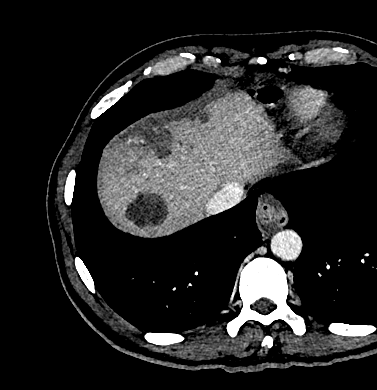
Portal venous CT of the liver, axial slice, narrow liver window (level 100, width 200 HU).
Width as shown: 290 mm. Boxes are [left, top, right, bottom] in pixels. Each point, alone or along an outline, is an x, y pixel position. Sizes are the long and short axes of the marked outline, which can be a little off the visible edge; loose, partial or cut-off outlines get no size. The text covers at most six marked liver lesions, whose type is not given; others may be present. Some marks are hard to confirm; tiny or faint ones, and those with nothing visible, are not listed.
There are four marked areas on this slice; they are parts of three liver lesions. (1a) Hypoattenuating part, mostly in the right hepatic lobe, subcapsular, at (152, 136). (2) 33 by 26 mm hypoattenuating mass in the right liver lobe, within [126, 193, 167, 226]. (1b) Hypoattenuating part, in the right liver lobe, at (131, 169). (3) Round hypoattenuating, poorly enhancing lesion, 10 by 9 mm, in the liver, within [197, 111, 208, 122]. Part 1a is hypoattenuating to the liver parenchyma by about 40 HU (65 versus 105 HU).